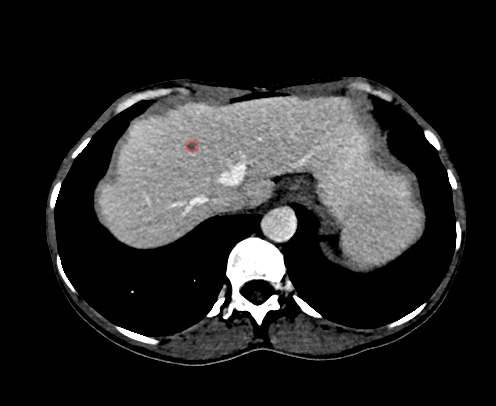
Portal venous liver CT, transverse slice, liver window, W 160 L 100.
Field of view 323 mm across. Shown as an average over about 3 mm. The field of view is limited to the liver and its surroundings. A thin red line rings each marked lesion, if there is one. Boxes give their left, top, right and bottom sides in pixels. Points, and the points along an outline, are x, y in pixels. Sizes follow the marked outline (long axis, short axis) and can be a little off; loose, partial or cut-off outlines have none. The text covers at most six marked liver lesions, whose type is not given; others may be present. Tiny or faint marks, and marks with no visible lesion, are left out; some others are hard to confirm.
A hypoattenuating lesion is seen in the liver; it measures about 0.7 cm on this slice. It is too small to characterize.